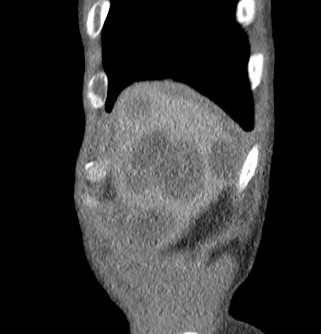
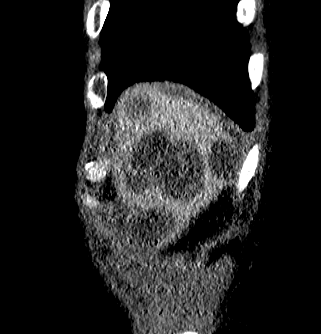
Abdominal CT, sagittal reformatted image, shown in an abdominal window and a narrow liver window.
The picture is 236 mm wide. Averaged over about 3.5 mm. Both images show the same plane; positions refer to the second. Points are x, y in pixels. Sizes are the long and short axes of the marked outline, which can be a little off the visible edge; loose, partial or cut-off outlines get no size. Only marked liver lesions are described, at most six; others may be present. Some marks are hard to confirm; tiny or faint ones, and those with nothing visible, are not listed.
This plane shows four marked areas that join into one lesion outside it. (1a) Hypoattenuating part, 6.0 x 5.4 cm, in the right hepatic lobe, at (175, 167). (1b) Hypoattenuating part in the right liver lobe, at (143, 233). (1c) 3.0 x 2.5 cm hypoattenuating part in the right lobe, posteriorly, at (224, 157). (1d) 1.8 x 1.4 cm hypoattenuating part in the right liver lobe, at (138, 106). Part 1a is hypoattenuating to the liver parenchyma by about 40 HU (35 versus 75 HU).